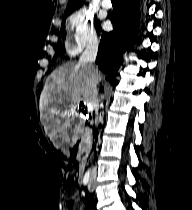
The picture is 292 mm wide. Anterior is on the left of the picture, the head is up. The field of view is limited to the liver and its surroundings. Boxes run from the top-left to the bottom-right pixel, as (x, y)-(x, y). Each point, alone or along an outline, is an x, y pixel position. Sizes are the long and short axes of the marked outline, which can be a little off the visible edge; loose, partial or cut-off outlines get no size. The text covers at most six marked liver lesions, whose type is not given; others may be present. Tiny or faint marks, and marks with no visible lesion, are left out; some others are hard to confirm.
CT of the liver, portal venous phase, sagittal reformatted image, liver window, W 180 L 100.
FINDINGS: A large lobulated hypoattenuating lesion is seen mostly in the left hepatic lobe. It measures about 85 HU against about 105 HU in the liver around it. It may consist of adjoining lesions. Position: (52, 114).
Summary: Large lobulated hypoattenuating lesion mostly in the left hepatic lobe on this plane.